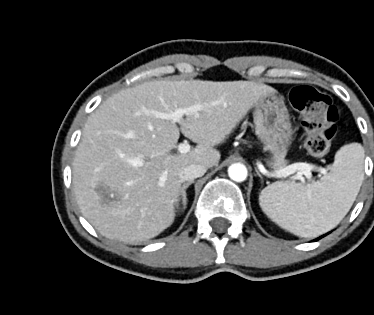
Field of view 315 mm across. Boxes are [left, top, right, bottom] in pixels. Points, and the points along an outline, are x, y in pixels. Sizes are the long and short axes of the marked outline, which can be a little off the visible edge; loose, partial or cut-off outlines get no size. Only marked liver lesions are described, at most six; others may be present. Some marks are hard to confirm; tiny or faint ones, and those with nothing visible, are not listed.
Abdominal CT, axial image, abdominal window (level 60, width 360 HU).
There is an ovoid hypoattenuating lesion in the right liver lobe, posteriorly, measuring about 2.5 x 1.7 cm. It measures about 75 HU against about 120 HU in the liver around it. Its edge follows 99,182 103,182 118,191 121,196 121,199 117,203 110,206 101,204 95,191 95,186.